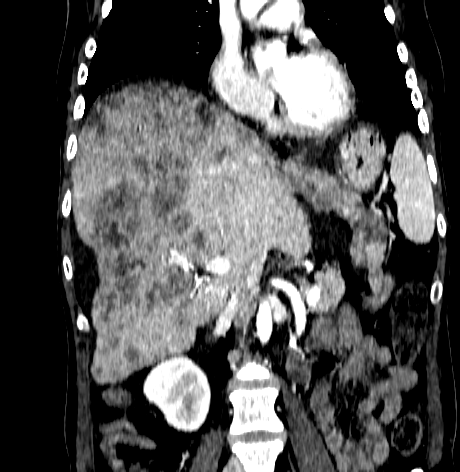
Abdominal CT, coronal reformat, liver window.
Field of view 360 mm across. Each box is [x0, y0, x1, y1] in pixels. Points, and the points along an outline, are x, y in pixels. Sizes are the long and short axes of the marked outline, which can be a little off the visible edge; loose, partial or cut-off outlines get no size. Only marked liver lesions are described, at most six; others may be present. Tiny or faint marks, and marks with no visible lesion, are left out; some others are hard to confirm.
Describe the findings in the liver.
There are at least eight marked areas on this plane; they are parts of at least four liver lesions. (1a) Large hypoattenuating part, in the right hepatic lobe, at (133, 227). (1b) Heterogeneous part, in the right liver lobe, at (115, 359). (2) Hypoattenuating lesion, in the left hepatic lobe, at (370, 233). (1c) Lobulated hypoattenuating part, in the liver, at (204, 117). (3) Hypoattenuating lesion in the right liver lobe, at (96, 121). (1d) Hypoattenuating part in the liver, at (245, 136).
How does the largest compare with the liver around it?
Part 1a's attenuation is about 75 HU; the adjacent liver is about 100 HU. It may consist of adjoining lesions.